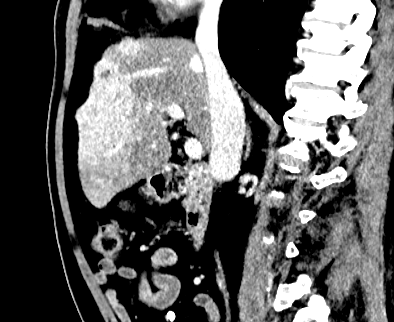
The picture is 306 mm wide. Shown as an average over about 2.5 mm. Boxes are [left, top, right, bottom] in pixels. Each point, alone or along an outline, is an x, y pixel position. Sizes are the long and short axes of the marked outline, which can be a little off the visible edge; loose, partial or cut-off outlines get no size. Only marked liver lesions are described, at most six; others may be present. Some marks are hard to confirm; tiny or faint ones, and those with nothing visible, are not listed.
Liver CT, sagittal reformat, narrow liver window (level 40, width 180 HU).
On this image: Lesion in the left liver lobe, about 0.8 cm. It is too small to characterize. It lies within [100, 70, 108, 78].
Summary: Lesion in the left liver lobe, 8 mm on this plane.